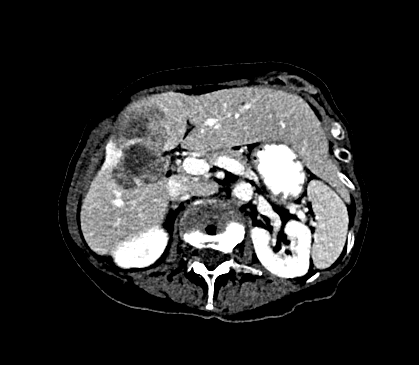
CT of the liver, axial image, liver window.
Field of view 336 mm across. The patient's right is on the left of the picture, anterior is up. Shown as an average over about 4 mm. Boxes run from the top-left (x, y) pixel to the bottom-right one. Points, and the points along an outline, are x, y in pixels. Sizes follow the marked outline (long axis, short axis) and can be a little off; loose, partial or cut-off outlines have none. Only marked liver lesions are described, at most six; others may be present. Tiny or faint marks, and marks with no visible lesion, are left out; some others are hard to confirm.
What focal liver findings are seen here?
There is a hypoattenuating mass in the liver, measuring about 71 x 41 mm.
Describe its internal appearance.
Its attenuation is about 85 HU; the adjacent liver is about 140 HU. It is heterogeneous, ranging from about 50 to 125 HU.
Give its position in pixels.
Outline: 143,106 155,106 164,115 161,125 165,130 166,140 160,151 164,169 161,178 155,182 124,188 118,185 112,177 112,170 121,157 121,150 115,138 115,129 128,111.